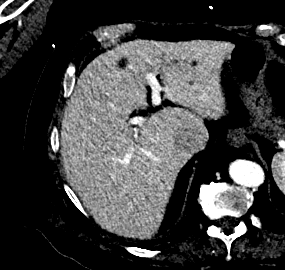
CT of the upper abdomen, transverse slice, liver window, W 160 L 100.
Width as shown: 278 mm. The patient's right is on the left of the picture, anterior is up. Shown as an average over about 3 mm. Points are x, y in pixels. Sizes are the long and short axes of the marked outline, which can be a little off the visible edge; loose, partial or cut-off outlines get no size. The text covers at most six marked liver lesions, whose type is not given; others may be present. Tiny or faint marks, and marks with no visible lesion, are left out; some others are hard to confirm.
Three marked liver lesions are seen on this slice. (1) Rounded hypoattenuating lesion in the right lobe, anteriorly, at (122, 63). This slice passes near its upper end. (2) 7 mm hypoattenuating lesion in the left lobe, at (194, 63). (3) Hypoattenuating lesion, in the left liver lobe, at (191, 82). It is larger on the slices above. Lesion 2 is too small to characterize. Lesion 1 is hypoattenuating to the liver parenchyma by about 90 HU (25 versus 115 HU). It is well circumscribed.